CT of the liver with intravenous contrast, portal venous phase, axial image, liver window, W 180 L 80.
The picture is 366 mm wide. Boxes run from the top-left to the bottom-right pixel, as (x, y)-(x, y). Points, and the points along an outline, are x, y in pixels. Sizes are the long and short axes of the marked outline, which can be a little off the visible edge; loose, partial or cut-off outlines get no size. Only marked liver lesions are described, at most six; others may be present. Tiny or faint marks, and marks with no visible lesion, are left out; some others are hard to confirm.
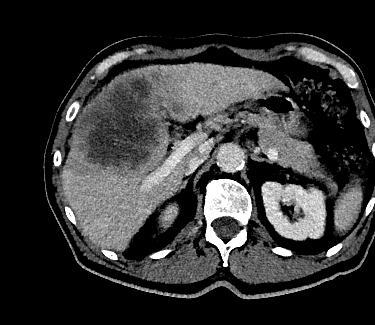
Findings: This slice shows at least two marked areas that join into one lesion outside it. (1a) Hypoattenuating, poorly enhancing part, 116 x 80 mm, mostly in the right hepatic lobe, within (78, 70)-(168, 174). (1b) Oval hypoattenuating part, 19 x 12 mm, in the liver, within (169, 99)-(184, 114). Part 1a's attenuation is about 40 HU; the adjacent liver is about 80 HU.